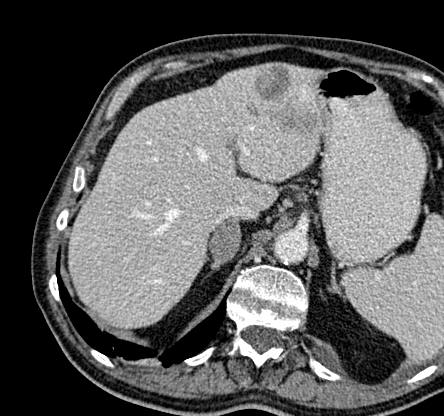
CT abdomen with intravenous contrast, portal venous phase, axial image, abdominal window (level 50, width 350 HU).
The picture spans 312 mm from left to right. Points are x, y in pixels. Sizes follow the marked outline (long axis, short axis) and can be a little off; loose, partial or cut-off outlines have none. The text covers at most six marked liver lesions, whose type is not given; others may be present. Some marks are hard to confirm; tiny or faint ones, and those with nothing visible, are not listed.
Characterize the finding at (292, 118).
Ovoid hypoattenuating lesion in the left hepatic lobe, about 31 by 21 mm. It measures about 80 HU against about 110 HU in the liver around it.
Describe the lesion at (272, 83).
Poorly enhancing, hypoattenuating focal lesion in the left liver lobe, about 26 by 24 mm. It is hypoattenuating to the liver parenchyma by about 60 HU (55 versus 115 HU). It is well circumscribed.